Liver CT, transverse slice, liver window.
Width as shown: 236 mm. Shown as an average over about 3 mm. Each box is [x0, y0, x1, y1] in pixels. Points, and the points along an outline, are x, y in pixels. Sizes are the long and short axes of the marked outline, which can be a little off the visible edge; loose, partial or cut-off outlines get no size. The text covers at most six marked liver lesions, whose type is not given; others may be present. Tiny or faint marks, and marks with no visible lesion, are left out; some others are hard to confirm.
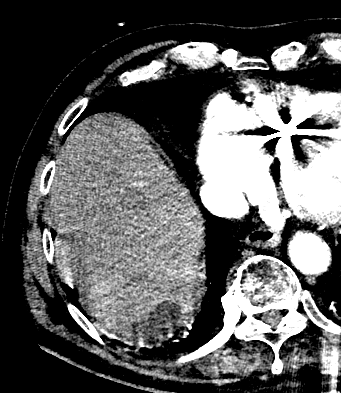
{"findings": "A hypoattenuating focal lesion is seen in the right lobe, toward the back.", "appearance": "Its attenuation is about 15 HU; the adjacent liver is about 50 HU.", "position": "(156, 323).", "impression": "Hypoattenuating focal lesion in the right lobe on this slice."}